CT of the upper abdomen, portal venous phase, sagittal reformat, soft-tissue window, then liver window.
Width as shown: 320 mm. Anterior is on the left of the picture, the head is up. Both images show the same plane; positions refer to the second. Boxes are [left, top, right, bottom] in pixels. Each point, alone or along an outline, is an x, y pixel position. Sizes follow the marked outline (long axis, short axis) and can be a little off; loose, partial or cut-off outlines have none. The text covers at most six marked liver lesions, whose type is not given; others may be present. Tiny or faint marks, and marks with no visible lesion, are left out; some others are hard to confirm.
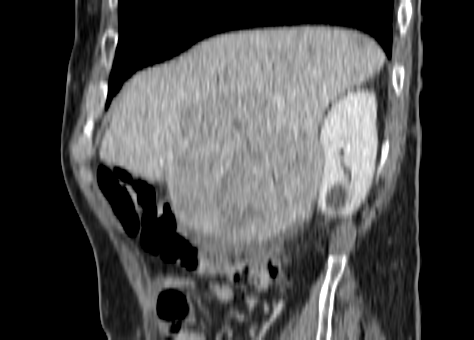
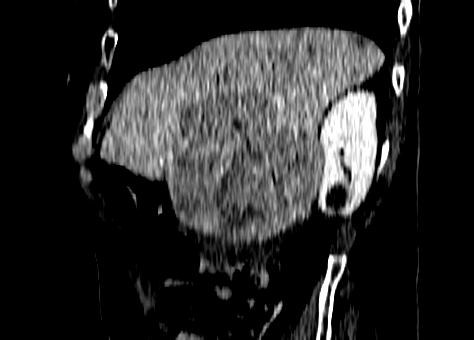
Findings: This plane shows two marked liver lesions. (1) Large hypoattenuating lesion in the right hepatic lobe, abutting the liver capsule, at (239, 182). (2) Hypoattenuating focal lesion, 9 mm, in the right hepatic lobe, posteriorly, within [350, 37, 364, 47]. Lesion 1's attenuation is about 90 HU; the adjacent liver is about 115 HU. It shows heterogeneous contrast enhancement, from about 50 to 120 HU.
Impression: Multiple liver lesions in the right lobe.